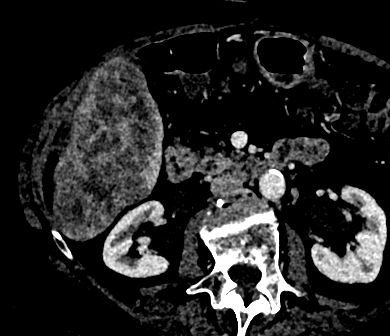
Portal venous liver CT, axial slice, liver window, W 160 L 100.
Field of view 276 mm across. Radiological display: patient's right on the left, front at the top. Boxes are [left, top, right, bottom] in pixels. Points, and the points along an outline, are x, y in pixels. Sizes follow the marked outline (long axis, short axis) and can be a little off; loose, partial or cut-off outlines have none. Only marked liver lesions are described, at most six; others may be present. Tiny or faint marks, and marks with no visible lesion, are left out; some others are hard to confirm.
FINDINGS: There is a mass lesion mainly in the right lobe, abutting the liver capsule, measuring about 12.9 x 6.7 cm. It lies within [54, 61, 158, 238].
Summary: Mass lesion mainly in the right lobe, 12.9 cm on this slice.